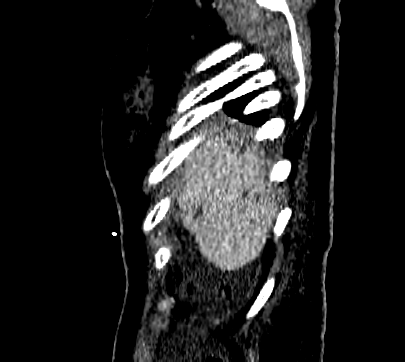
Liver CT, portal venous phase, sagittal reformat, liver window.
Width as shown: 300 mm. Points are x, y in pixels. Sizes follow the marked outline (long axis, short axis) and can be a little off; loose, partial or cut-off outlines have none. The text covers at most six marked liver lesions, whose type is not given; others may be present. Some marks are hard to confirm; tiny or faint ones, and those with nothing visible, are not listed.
{"findings": "There is a hypoattenuating lesion in the right liver lobe, measuring about 10 by 6 mm.", "position": "(199, 210).", "impression": "Hypoattenuating lesion, 1.0 cm, in the right liver lobe."}